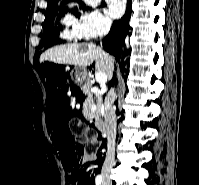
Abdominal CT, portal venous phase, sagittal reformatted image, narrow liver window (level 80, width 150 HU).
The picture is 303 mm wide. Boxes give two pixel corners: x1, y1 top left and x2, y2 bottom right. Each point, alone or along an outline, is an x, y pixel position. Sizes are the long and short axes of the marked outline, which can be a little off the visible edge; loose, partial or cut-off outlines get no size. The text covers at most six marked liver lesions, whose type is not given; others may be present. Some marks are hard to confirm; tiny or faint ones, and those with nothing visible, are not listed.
Round hypoattenuating lesion in the left hepatic lobe, about 17 x 16 mm. Its attenuation is about 85 HU; the adjacent liver is about 120 HU. Position: x1=78 y1=43 x2=88 y2=52.